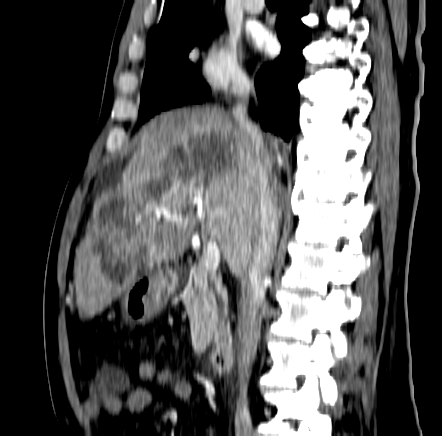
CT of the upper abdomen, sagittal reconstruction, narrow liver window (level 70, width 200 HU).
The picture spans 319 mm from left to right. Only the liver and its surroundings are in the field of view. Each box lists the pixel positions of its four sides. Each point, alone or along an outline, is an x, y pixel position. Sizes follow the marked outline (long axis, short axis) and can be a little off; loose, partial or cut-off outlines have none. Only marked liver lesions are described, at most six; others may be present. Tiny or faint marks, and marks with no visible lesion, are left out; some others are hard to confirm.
This plane shows at least two marked liver lesions. (1) Large lobulated hypoattenuating mass, mainly in the left lobe, at (208, 154). (2) Lobulated hypoattenuating lesion, 66 x 39 mm overall, in the left hepatic lobe, outline (108, 194) (120, 194) (124, 197) (133, 224) (142, 228) (147, 253) (144, 262) (136, 262) (132, 266) (124, 283) (111, 283) (100, 269) (96, 256) (91, 252) (93, 242) (96, 242) (101, 234) (97, 211). Lesion 1 is hypoattenuating to the liver parenchyma by about 30 HU (50 versus 80 HU). It is heterogeneous, ranging from about 30 to 85 HU. Its outline is notched, as when neighboring lesions touch.